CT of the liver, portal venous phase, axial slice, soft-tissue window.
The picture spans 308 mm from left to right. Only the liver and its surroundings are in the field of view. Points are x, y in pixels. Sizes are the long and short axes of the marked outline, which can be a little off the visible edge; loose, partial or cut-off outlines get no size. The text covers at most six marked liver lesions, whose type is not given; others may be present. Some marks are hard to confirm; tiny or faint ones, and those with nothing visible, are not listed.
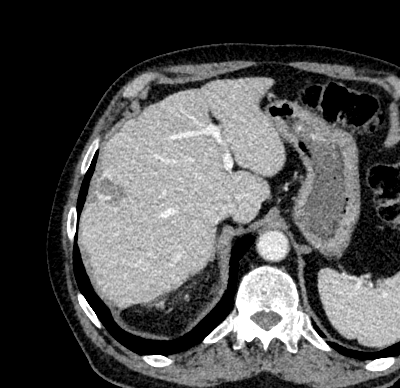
{"findings": "This slice shows a hypoattenuating lesion in the right liver lobe.", "appearance": "It measures about 70 HU against about 120 HU in the liver around it.", "position": "(106, 188).", "impression": "Hypoattenuating lesion in the right liver lobe on this slice."}